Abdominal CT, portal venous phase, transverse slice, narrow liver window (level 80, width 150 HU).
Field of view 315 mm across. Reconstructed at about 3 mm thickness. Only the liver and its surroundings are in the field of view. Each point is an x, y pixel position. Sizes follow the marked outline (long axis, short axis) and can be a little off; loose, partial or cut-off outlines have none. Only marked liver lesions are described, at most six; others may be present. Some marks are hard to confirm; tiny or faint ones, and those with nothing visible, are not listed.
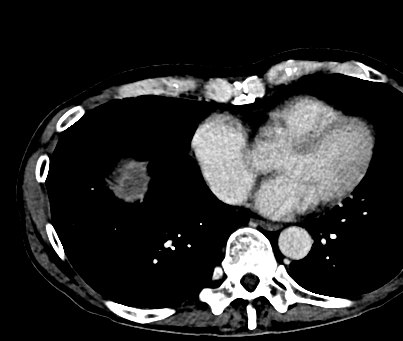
{"findings": "This slice shows a slightly hypoattenuating lesion in the right liver lobe. It is larger on the slices below.", "appearance": "It measures about 50 HU against about 65 HU in the liver around it.", "position": "It lies at (134, 184).", "impression": "Slightly hypoattenuating lesion in the right liver lobe on this slice."}